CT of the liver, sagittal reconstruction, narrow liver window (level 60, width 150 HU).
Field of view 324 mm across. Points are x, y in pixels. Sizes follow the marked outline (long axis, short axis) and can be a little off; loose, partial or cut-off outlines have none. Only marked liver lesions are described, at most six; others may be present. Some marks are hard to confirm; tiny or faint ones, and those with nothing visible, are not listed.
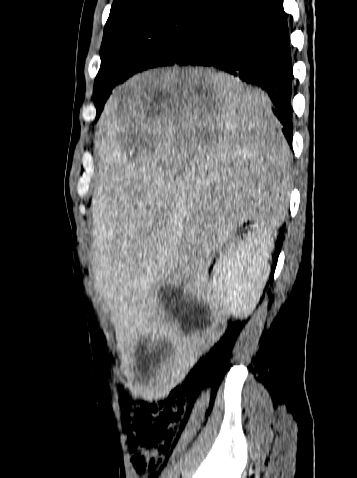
Three marked liver lesions are seen on this plane. (1) 104 by 93 mm slightly hypoattenuating mass mainly in the right lobe, at (169, 119). (2) Hypoattenuating lesion, 58 by 36 mm, in the right lobe, at (190, 314). (3) Hypoattenuating lesion, 50 by 33 mm, in the right lobe, at (148, 355). Lesion 1 measures about 60 HU against about 75 HU in the liver around it.